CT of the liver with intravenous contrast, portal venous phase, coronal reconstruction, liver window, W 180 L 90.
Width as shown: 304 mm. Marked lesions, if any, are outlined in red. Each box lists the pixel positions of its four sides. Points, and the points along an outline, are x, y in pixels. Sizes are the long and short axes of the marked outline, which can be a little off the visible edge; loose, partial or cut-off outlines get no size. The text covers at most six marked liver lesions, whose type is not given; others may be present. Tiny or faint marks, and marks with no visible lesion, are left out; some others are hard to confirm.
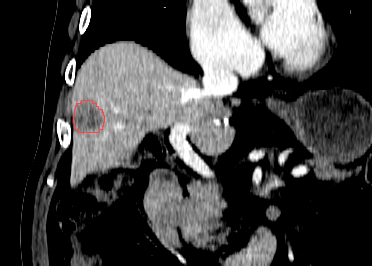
This plane shows a rounded hypoattenuating lesion in the right lobe, about 28 x 25 mm. It measures about 80 HU against about 115 HU in the liver around it.